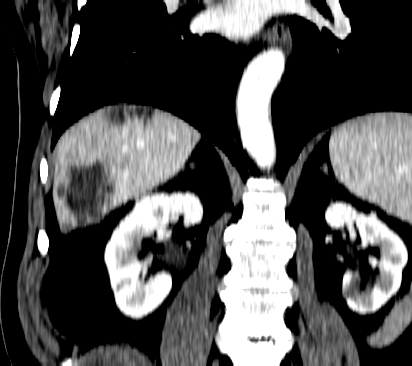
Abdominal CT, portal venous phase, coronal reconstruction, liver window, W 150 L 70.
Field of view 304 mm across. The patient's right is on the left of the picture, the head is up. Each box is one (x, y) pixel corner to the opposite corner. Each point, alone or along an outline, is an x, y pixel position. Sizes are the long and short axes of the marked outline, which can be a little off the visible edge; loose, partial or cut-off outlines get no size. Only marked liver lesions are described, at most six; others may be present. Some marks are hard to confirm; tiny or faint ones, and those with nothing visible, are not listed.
Findings: Two focal liver lesions are marked on this plane. (1) 48 x 41 mm hypoattenuating mass lesion in the right hepatic lobe, outline 89,163 104,163 109,169 110,182 113,186 112,202 99,219 94,219 93,222 77,222 77,220 71,216 66,203 57,195 57,190 60,183 65,182 70,166 88,166. (2) Lobulated poorly enhancing, hypoattenuating mass lesion in the right liver lobe, subcapsular, at (117, 116). This plane passes near its edge. Lesion 1's attenuation is about 30 HU; the adjacent liver is about 95 HU. It is partially enhancing, ranging from about 15 to 65 HU.
Summary: Two liver lesions in the right lobe, the largest 4.8 cm on this plane.